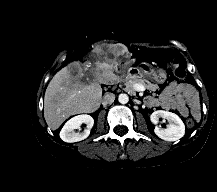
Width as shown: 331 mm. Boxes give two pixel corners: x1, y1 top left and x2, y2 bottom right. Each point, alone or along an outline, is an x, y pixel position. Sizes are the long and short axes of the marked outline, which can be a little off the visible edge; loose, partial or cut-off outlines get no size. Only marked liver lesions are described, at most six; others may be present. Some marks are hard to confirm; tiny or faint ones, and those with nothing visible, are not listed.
Portal venous abdominal CT, axial image, liver window.
On this image: This slice shows a large hypoattenuating mass lesion in the liver. Its attenuation is about 75 HU; the adjacent liver is about 100 HU. It could be a cluster of lesions or two adjacent lesions that have merged. It lies at (119, 61).
Summary: Large hypoattenuating mass lesion in the liver on this slice.